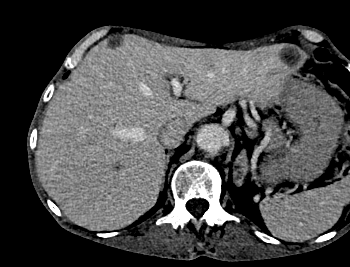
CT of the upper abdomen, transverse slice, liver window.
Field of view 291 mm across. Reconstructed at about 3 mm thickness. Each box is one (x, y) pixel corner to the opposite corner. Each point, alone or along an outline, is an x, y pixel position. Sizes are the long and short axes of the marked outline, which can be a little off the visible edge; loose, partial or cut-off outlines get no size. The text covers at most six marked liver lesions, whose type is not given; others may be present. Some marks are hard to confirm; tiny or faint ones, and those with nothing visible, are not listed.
On this image: Three focal liver lesions are marked on this slice. (1) 19 x 18 mm round hypoattenuating focal lesion in the left hepatic lobe, outline 285,46 295,47 300,53 300,59 298,63 293,67 288,66 280,59 279,53 282,48. (2) 14 x 11 mm hypoattenuating lesion in the liver, outline 113,35 120,35 122,38 121,45 115,48 111,48 107,44 109,37. (3) Hypoattenuating focal lesion in the right liver lobe, at (117, 167). Lesion 1 measures about 45 HU against about 95 HU in the liver around it.
Impression: Multiple liver lesions in both lobes, up to 1.9 cm here. All are hypoattenuating to the liver.